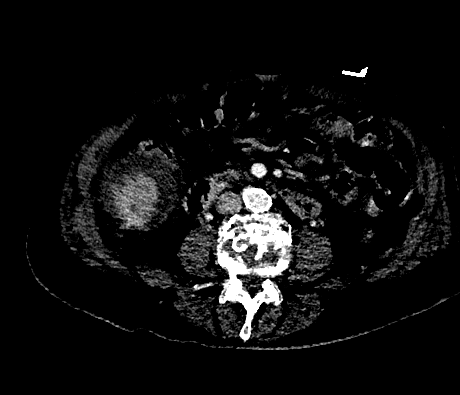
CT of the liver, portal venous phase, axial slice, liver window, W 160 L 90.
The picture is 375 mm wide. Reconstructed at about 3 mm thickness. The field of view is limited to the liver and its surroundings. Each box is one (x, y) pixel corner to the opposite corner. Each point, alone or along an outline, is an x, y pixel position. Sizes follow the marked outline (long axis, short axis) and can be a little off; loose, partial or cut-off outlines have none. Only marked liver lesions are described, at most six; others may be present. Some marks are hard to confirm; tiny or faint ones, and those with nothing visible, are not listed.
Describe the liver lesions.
This slice shows a lesion in the right lobe. This slice passes near its lower end.
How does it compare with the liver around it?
It is partially enhancing, ranging from about 10 to 95 HU.
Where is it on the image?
Position: (139, 183).